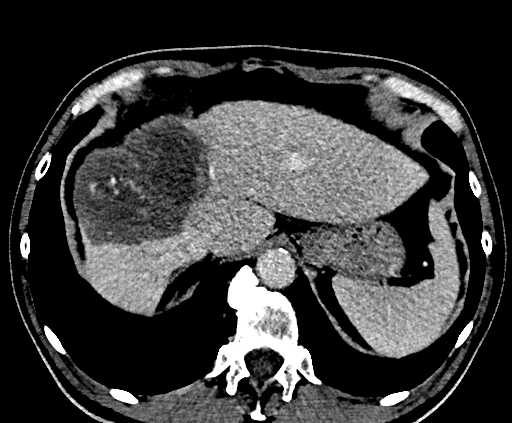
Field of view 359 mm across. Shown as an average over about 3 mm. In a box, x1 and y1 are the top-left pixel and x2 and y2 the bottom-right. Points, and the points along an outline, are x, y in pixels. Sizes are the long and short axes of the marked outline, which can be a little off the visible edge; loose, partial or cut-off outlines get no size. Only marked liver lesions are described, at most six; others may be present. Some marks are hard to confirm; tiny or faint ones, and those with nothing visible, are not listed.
CT of the liver with intravenous contrast, portal venous phase, transverse slice, liver window, W 150 L 80.
FINDINGS: This slice shows an oval poorly enhancing, hypoattenuating mass mostly in the right hepatic lobe, about 109 x 76 mm. Its attenuation is about 45 HU; the adjacent liver is about 90 HU. Outline: 166,119 176,120 197,135 205,138 208,146 206,155 208,186 204,195 190,205 181,228 176,233 158,239 145,240 138,244 92,243 84,232 75,205 75,189 80,171 89,159 95,155 123,149 134,132.
Impression: Oval poorly enhancing, hypoattenuating mass, 10.9 cm, mostly in the right hepatic lobe.